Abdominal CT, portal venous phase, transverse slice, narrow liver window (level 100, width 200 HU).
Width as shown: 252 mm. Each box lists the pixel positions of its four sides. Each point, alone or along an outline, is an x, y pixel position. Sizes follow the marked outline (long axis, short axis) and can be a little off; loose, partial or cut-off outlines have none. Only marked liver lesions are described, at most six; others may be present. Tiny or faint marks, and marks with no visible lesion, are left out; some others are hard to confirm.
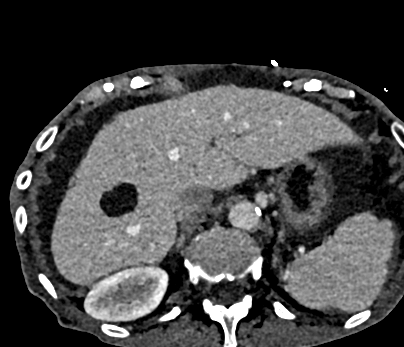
This slice shows a hypoattenuating focal lesion in the right liver lobe, about 23 by 18 mm. Its attenuation is about 15 HU; the adjacent liver is about 110 HU. It is well defined. Its outline runs through (120, 184) (128, 184) (134, 189) (135, 204) (132, 209) (122, 214) (110, 215) (102, 206) (102, 198) (105, 193).